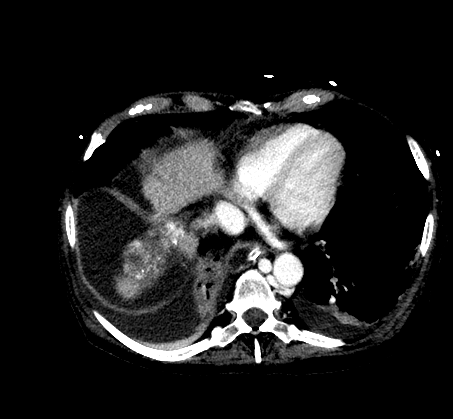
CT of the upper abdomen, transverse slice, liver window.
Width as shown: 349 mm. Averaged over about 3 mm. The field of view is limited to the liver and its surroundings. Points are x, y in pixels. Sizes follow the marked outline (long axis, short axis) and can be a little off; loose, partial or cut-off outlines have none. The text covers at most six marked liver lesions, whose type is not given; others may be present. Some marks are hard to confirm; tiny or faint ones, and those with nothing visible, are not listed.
FINDINGS: A hypoattenuating lesion is seen in the right lobe. It measures about 80 HU against about 115 HU in the liver around it. It is heterogeneous, ranging from about 50 to 115 HU. Position: (155, 251).
IMPRESSION: Hypoattenuating lesion in the right lobe on this slice.